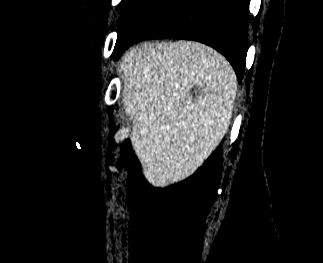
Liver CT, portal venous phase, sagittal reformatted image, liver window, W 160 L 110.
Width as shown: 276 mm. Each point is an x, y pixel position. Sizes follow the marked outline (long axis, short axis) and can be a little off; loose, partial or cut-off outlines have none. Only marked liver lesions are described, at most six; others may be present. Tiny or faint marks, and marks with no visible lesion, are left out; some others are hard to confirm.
A hypoattenuating focal lesion is seen in the right lobe; it measures about 17 x 14 mm on this plane. It is hypoattenuating to the liver parenchyma by about 40 HU (100 versus 140 HU).